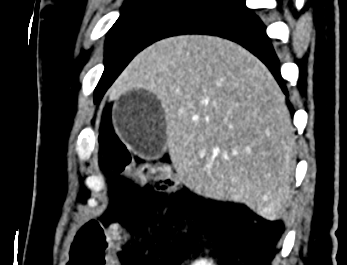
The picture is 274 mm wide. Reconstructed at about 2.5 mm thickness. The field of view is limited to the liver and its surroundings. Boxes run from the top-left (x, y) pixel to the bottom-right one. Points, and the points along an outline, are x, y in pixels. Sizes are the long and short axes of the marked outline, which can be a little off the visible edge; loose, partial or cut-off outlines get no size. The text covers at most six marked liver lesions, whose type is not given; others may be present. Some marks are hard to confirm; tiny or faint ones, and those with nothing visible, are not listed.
Liver CT, sagittal reformat, narrow liver window (level 50, width 200 HU).
There is a hyperattenuating focal lesion in the right liver lobe, posteriorly. It is hyperattenuating to the liver parenchyma by about 20 HU (95 versus 75 HU). It lies at (269, 210).